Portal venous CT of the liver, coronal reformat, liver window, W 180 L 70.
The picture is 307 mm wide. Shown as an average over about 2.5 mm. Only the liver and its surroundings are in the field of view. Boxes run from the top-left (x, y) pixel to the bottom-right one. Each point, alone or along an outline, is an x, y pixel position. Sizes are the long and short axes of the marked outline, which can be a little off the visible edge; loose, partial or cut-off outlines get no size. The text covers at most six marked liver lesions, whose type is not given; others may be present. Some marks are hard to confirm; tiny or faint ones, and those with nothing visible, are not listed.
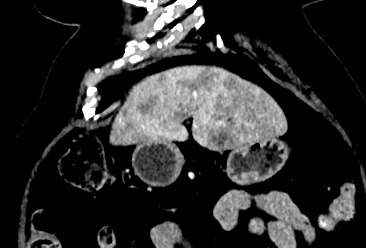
FINDINGS: This plane shows at least four marked areas, which belong to at least two liver lesions. (1a) Large slightly hypoattenuating part in the left lobe, subcapsular, at (242, 110). (1b) Hypoattenuating part in the left liver lobe, 33 x 20 mm overall, within (178, 68) to (216, 92). (1c) Ovoid hypoattenuating part, 20 x 12 mm, in the left liver lobe, within (137, 96) to (157, 114). (2) Hypoattenuating focal lesion, in the left lobe, at (183, 113). This plane passes near its edge. Part 1a measures about 85 HU against about 100 HU in the liver around it.
Conclusion: Multiple liver lesions in the left lobe. All are hypoattenuating to the liver.